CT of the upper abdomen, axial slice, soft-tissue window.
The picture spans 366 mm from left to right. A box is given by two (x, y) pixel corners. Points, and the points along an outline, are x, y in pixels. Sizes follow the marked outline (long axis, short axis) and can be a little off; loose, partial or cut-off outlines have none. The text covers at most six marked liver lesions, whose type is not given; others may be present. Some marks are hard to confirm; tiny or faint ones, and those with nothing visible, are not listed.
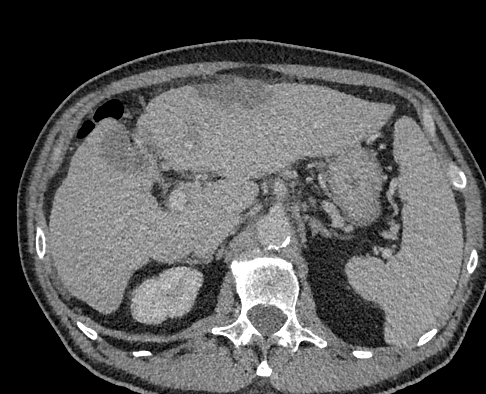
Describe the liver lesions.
One marked liver lesion appears as two separate parts on this slice. (1a) Hypoattenuating part, 4.6 x 2.7 cm, in the right liver lobe, outline (113, 126) (119, 126) (123, 128) (127, 133) (129, 143) (133, 147) (142, 150) (150, 157) (150, 164) (144, 172) (135, 174) (118, 170) (101, 156) (100, 149) (98, 147) (98, 136) (103, 129). (1b) Hypoattenuating part, 5.7 x 2.3 cm, in the left liver lobe, outline (229, 76) (240, 76) (247, 79) (258, 80) (263, 84) (264, 88) (271, 93) (271, 96) (266, 102) (252, 108) (247, 108) (238, 103) (231, 103) (226, 105) (220, 104) (213, 100) (204, 99) (198, 94) (197, 88) (199, 86) (216, 84).
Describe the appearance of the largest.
Part 1a is hypoattenuating to the liver parenchyma by about 35 HU (40 versus 75 HU).